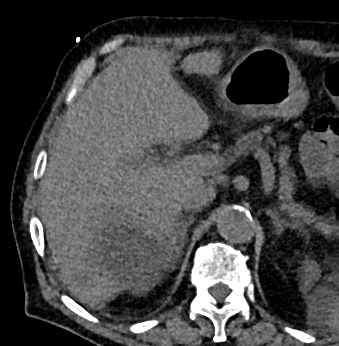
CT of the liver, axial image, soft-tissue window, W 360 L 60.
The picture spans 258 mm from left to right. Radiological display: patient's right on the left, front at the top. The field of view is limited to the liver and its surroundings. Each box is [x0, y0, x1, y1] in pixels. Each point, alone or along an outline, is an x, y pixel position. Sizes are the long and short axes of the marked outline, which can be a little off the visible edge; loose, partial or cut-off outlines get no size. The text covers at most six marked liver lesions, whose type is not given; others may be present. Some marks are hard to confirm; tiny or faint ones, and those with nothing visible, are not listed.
This slice shows at least two marked areas that join into one lesion outside it. (1a) Round part, 62 x 58 mm, in the right hepatic lobe, within [86, 207, 162, 286]. (1b) Part in the right hepatic lobe, toward the back, at (83, 279).